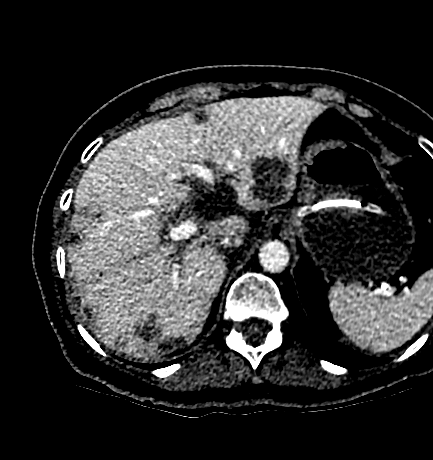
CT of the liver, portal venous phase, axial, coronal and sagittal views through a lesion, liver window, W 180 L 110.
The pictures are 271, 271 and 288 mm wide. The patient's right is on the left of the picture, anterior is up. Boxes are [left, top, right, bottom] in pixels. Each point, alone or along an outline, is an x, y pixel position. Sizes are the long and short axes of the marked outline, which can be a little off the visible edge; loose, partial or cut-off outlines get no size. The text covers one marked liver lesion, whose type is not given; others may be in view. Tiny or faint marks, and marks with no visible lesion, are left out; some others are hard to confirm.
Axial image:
There is a round hypoattenuating, poorly enhancing mass in the liver, measuring about 3.1 x 3.0 cm. Its attenuation is about 45 HU; the adjacent liver is about 130 HU. It is well circumscribed. Outline: 259,157 276,157 286,161 290,165 292,171 290,182 287,193 283,199 270,203 254,197 251,190 253,184 251,166.
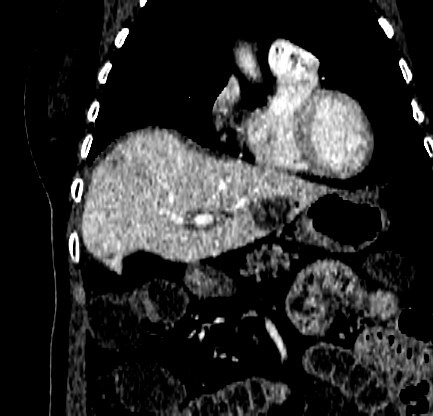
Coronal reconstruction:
2.8 x 2.3 cm. Its edge follows 275,195 280,195 281,198 289,198 289,201 293,202 291,217 288,223 281,229 276,229 275,233 263,233 262,229 255,226 252,211 254,205 260,202 261,198 274,198.
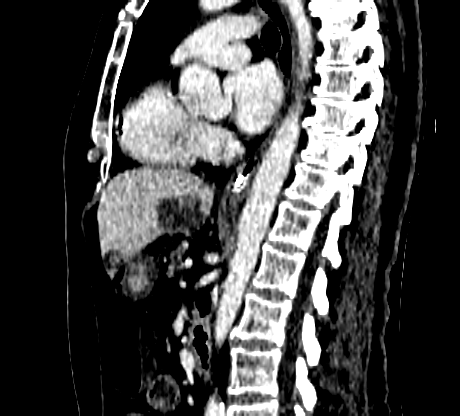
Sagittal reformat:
3.0 x 2.7 cm. Its edge follows 182,195 192,195 193,198 198,198 202,214 202,223 197,227 197,229 189,229 188,233 167,233 167,230 161,229 158,223 157,208 159,202 162,201 162,198 181,198.
IMPRESSION: The lesion has a longest axial diameter of 31 mm over all slices, spans 24 mm from top to bottom and holds about 10 mL.